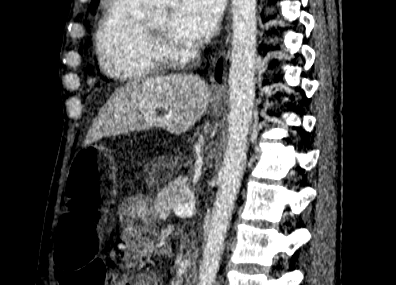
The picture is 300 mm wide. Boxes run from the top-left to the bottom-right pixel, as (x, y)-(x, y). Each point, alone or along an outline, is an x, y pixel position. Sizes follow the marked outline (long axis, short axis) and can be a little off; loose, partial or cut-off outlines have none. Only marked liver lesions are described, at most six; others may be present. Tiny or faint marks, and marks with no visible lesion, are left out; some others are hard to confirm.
CT of the upper abdomen, portal venous phase, sagittal reformatted image, narrow liver window (level 90, width 200 HU).
{"findings": "This plane shows a hypoattenuating lesion in the left hepatic lobe, about 9 by 7 mm.", "position": "Its edge follows (158, 107) (164, 108) (166, 111) (164, 115) (158, 116) (155, 114) (155, 110).", "impression": "Hypoattenuating lesion in the left hepatic lobe, up to 9 mm here."}